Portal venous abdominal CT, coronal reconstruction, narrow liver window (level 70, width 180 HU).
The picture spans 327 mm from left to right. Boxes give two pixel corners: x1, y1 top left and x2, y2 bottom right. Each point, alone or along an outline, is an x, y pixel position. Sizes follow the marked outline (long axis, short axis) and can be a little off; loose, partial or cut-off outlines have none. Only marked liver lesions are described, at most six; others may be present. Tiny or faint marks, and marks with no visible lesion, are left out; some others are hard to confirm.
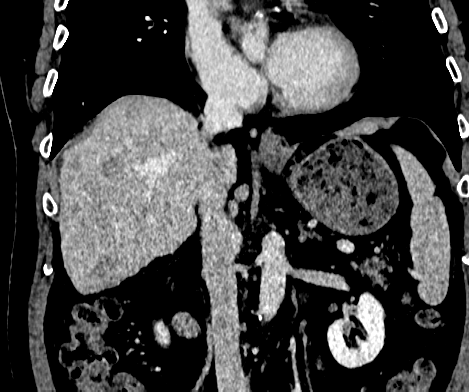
Two focal liver lesions are marked on this plane. (1) 2.2 x 2.0 cm rounded hypoattenuating focal lesion in the right liver lobe, subcapsular, outline 105,255 106,257 110,257 115,260 118,265 118,277 116,282 110,284 109,286 104,286 91,274 91,270 95,262. (2) 1.8 x 1.6 cm rounded hypoattenuating lesion in the right hepatic lobe, outline 112,156 118,156 124,163 125,171 121,177 110,177 109,175 105,175 102,171 102,163. Lesion 1's attenuation is about 70 HU; the adjacent liver is about 90 HU.